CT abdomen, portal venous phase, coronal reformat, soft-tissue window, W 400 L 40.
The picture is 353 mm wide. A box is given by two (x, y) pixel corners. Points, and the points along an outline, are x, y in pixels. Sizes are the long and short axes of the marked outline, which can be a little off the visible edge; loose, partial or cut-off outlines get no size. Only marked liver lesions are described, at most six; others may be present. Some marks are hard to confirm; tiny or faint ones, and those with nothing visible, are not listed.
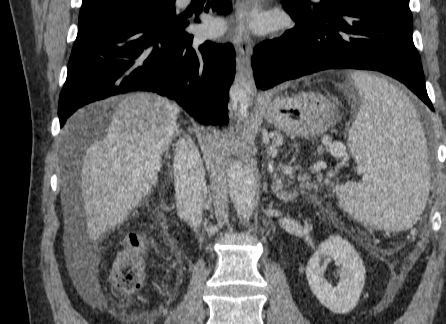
FINDINGS: A hypoattenuating lesion is seen in the right liver lobe, subcapsular; it measures about 48 x 38 mm on this plane. It measures about 60 HU against about 85 HU in the liver around it. It lies within (112, 97)-(169, 139).
IMPRESSION: Hypoattenuating lesion in the right liver lobe, up to 4.8 cm here.